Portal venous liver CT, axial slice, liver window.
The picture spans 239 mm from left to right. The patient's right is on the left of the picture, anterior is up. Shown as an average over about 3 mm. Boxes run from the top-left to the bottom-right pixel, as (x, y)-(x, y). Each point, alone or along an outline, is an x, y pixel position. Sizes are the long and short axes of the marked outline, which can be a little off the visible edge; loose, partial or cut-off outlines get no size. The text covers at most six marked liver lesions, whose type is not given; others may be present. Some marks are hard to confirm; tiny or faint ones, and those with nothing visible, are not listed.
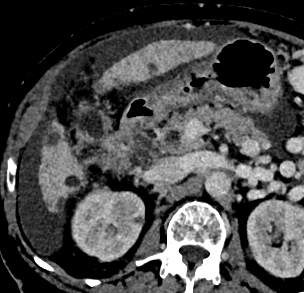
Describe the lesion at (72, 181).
Hypoattenuating focal lesion in the right lobe, about 12 by 10 mm. It is hypoattenuating to the liver parenchyma by about 80 HU (10 versus 90 HU). Its margin is well defined.
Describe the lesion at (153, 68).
Hypoattenuating focal lesion in the left lobe, about 8 mm.
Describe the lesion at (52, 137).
Rounded hypoattenuating lesion in the right hepatic lobe. This slice passes near its upper end. It measures about 30 HU against about 85 HU in the liver around it.